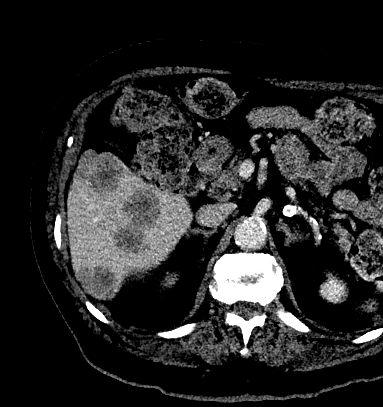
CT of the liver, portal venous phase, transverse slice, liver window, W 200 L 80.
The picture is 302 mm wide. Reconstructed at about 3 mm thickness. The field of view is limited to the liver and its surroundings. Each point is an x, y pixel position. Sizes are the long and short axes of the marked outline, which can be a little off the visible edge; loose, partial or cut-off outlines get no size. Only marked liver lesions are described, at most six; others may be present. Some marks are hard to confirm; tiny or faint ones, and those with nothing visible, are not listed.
FINDINGS: This slice shows three marked liver lesions. (1) Lobulated hypoattenuating, poorly enhancing lesion in the right liver lobe, at (142, 208). It is larger on the slices above. (2) Round poorly enhancing, hypoattenuating lesion, 38 x 32 mm, in the right lobe, abutting the liver capsule, at (102, 174). (3) 33 x 24 mm oval poorly enhancing, hypoattenuating mass in the right lobe, toward the back, at (99, 281). Lesion 1's attenuation is about 55 HU; the adjacent liver is about 95 HU. It may consist of adjoining lesions.
Conclusion: Multiple liver lesions in the right lobe. All are hypoattenuating to the liver.